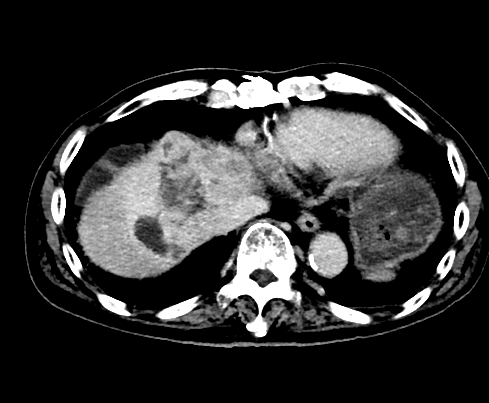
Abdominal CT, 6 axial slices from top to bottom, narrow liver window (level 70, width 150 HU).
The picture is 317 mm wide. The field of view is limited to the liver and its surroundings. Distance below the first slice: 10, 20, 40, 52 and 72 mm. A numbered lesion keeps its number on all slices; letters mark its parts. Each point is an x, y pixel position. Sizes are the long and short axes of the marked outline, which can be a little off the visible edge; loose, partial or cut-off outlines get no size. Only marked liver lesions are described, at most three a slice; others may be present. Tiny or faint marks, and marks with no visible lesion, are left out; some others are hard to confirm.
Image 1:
One marked liver lesion appears as two separate parts on this slice. (1a) Mildly hypoattenuating part mainly in the right lobe, at (191, 174). (1b) 2.9 x 1.8 cm oval hypoattenuating part in the right lobe, at (149, 230). Part 1a measures about 85 HU against about 100 HU in the liver around it. It is heterogeneous, ranging from about 50 to 105 HU.
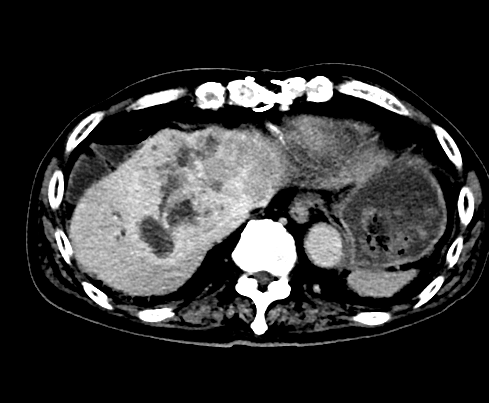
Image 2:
(1) A large hypoattenuating mass lesion is seen mainly in the right lobe. It measures about 80 HU against about 105 HU in the liver around it. Its attenuation is heterogeneous, from about 30 to 105 HU. Location on the image: (189, 172).
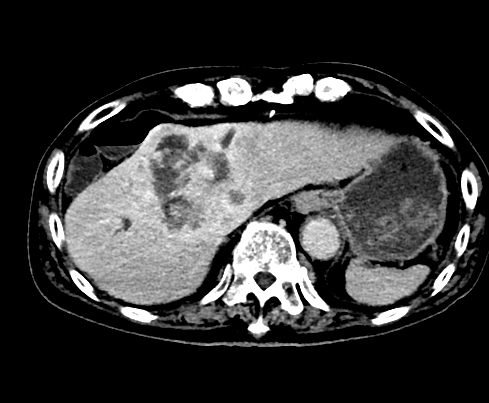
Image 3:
(1) There is a large hypoattenuating lesion mainly in the right lobe. It measures about 75 HU against about 110 HU in the liver around it. Its attenuation is heterogeneous, from about 35 to 110 HU. It lies at (186, 176).
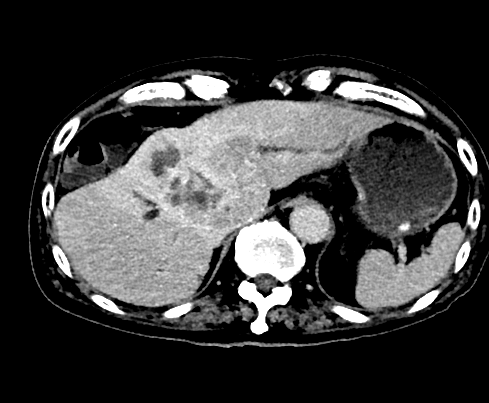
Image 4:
This slice shows two marked areas that join into one lesion outside it. (1a) Large hypoattenuating part mainly in the right lobe, at (195, 192). (1b) 3.2 x 2.2 cm slightly hypoattenuating part in the liver, at (229, 160). Part 1a is hypoattenuating to the liver parenchyma by about 35 HU (75 versus 110 HU). Its attenuation is heterogeneous, from about 45 to 105 HU.
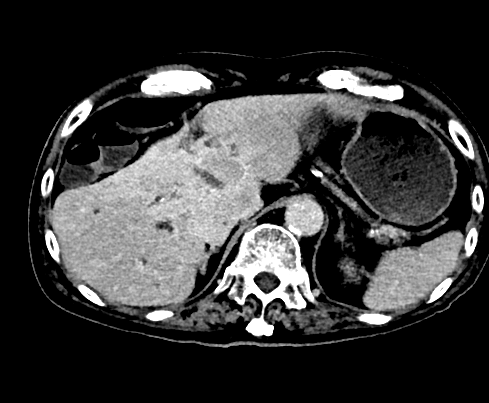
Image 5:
This slice shows two marked liver lesions. (1) Lobulated faintly hypoattenuating focal lesion in the liver, at (223, 167). It is larger on the slices above. (2) Hypoattenuating lesion, 0.4 cm, in the right hepatic lobe, at (96, 211). At this size, lesion 2 is too small to characterize. Lesion 1's attenuation is about 95 HU; the adjacent liver is about 105 HU. It could be a cluster of lesions or two adjacent lesions that have merged.
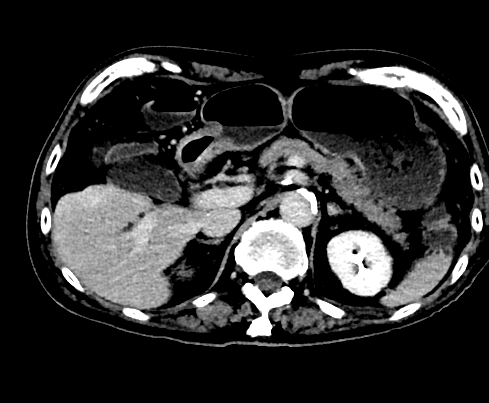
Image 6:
No liver lesion is outlined on this slice. The liver measures about 95 HU.
Impression: These slices show two marked liver lesions in the right lobe.